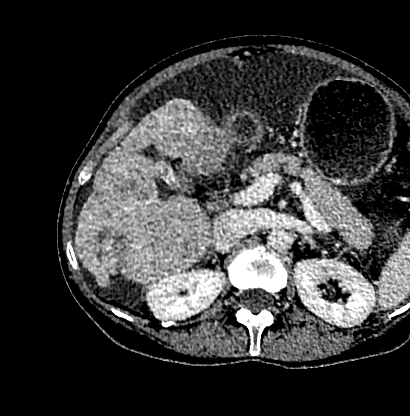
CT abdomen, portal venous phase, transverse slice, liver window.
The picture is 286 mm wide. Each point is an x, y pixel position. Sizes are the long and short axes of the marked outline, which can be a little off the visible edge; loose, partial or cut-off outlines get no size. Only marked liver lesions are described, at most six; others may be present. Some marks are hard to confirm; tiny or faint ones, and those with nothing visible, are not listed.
Description: At least two marked liver lesions are seen on this slice. (1) Hypoattenuating lesion, in the right hepatic lobe, at (119, 242). (2) Hypoattenuating lesion in the right lobe, at (131, 185). It is larger on the slices above. Lesion 1 measures about 65 HU against about 105 HU in the liver around it.
Summary: Multiple liver lesions in the right lobe.